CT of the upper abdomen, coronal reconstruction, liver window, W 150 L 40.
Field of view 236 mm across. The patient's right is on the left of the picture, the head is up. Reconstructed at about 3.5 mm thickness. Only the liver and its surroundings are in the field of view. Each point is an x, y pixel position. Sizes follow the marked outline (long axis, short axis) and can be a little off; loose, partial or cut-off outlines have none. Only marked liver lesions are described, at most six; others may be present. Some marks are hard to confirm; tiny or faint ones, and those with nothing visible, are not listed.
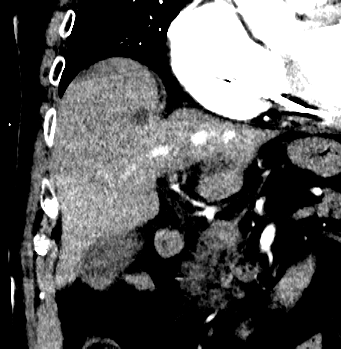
FINDINGS: Two focal liver lesions are marked on this plane. (1) 13 x 12 mm hypoattenuating lesion in the right hepatic lobe, at (141, 116). (2) Hypoattenuating lesion, in the liver, at (217, 165). Only its margin lies in this plane. Lesion 1's attenuation is about 10 HU; the adjacent liver is about 50 HU.
Impression: Two liver lesions on this plane.